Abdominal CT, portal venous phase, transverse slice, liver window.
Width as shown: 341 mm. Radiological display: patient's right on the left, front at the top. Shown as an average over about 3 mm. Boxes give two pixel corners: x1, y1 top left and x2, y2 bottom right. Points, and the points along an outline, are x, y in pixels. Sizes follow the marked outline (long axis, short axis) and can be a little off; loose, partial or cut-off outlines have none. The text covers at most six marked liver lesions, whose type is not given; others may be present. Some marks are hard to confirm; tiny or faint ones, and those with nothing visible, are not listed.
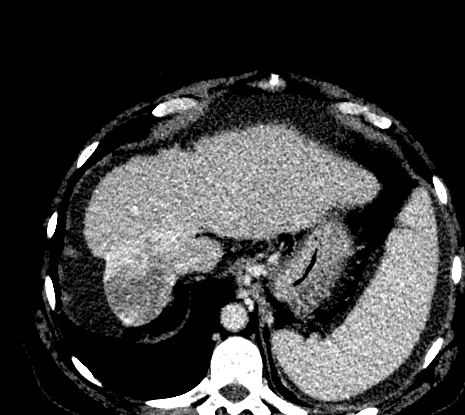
A hypoattenuating mass is seen mostly in the right hepatic lobe. It is hypoattenuating to the liver parenchyma by about 25 HU (80 versus 105 HU). It lies at (145, 281).